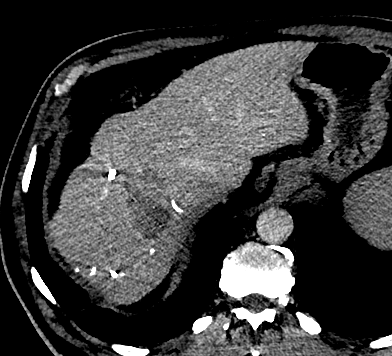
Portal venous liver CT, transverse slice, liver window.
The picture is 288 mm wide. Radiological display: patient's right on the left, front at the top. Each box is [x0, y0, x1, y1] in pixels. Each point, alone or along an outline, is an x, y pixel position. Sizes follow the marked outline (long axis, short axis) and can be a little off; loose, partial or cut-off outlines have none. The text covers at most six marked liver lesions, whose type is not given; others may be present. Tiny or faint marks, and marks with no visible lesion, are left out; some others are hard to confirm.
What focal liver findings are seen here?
A lobulated hypoattenuating mass lesion is seen in the right liver lobe.
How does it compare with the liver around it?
It measures about 55 HU against about 80 HU in the liver around it. It could be a cluster of lesions or two adjacent lesions that have merged.
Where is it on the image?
Position: (146, 218).